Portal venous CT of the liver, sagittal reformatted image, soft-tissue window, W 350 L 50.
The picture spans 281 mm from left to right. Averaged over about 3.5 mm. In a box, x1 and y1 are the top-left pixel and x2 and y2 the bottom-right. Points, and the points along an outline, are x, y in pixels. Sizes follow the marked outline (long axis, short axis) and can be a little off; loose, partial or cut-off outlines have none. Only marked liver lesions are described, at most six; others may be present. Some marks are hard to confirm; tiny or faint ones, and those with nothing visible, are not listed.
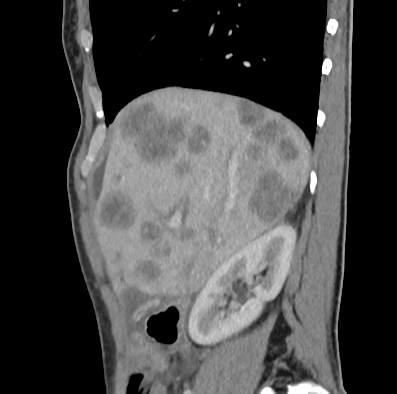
FINDINGS: This plane shows four marked areas, which belong to three liver lesions. (1) Large poorly enhancing, hypoattenuating lesion in the right liver lobe, at (271, 196). (2) Lobulated hypoattenuating, poorly enhancing mass lesion, 66 by 38 mm overall, in the liver, within x1=119 y1=102 x2=209 y2=177. (3a) Hypoattenuating part in the liver, at (158, 241). (3b) Hypoattenuating part in the liver, at (117, 211). Lesion 1 measures about 50 HU against about 95 HU in the liver around it. Its outline is notched, as when neighboring lesions touch.
Conclusion: Multiple liver lesions. All are hypoattenuating to the liver.